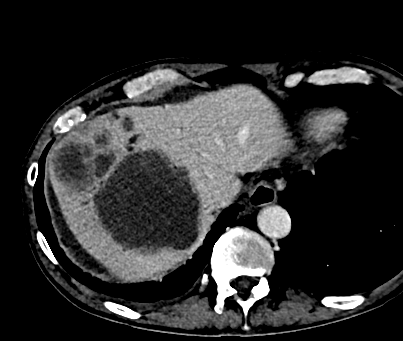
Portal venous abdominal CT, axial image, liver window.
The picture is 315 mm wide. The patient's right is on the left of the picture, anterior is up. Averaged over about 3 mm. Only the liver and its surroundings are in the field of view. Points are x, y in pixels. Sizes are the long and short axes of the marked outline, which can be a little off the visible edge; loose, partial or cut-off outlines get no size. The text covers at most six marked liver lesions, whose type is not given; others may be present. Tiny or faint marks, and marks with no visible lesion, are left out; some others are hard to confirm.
{"findings": "One marked liver lesion appears as two separate parts on this slice. (1a) Hypoattenuating part, 13.0 x 7.7 cm overall, mainly in the right lobe, at (147, 203). (1b) Hypoattenuating part, 1.2 x 0.9 cm, in the right liver lobe, at (127, 124).", "appearance": "Part 1a is hypoattenuating to the liver parenchyma by about 60 HU (30 versus 90 HU). Its outline is notched, as when neighboring lesions touch."}